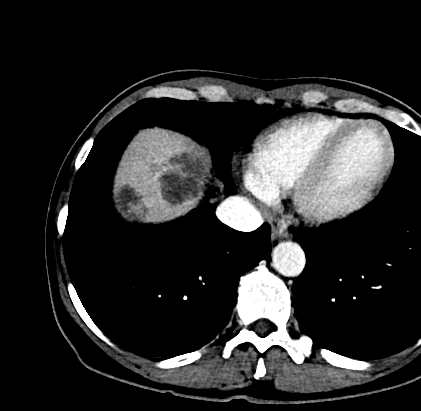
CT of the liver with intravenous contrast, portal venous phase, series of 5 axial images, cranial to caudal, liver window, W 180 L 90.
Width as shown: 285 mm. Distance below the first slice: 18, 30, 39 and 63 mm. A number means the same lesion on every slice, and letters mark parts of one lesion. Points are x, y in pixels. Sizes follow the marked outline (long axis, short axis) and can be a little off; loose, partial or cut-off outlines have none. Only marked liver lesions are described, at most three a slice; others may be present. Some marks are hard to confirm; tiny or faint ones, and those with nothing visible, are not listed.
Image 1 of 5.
This slice shows two marked liver lesions. (1) Oval hypoattenuating, poorly enhancing lesion, 38 x 25 mm, in the liver, at (181, 181). (2) Poorly enhancing, hypoattenuating focal lesion in the right hepatic lobe, at (127, 199). It is larger on the slices below. Lesion 1's attenuation is about 50 HU; the adjacent liver is about 105 HU.
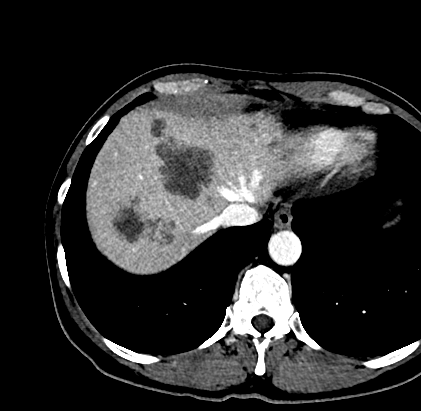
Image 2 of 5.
Four focal liver lesions are marked on this slice. (1) Rounded hypoattenuating, poorly enhancing lesion, 45 x 39 mm, in the liver, at (187, 170). (2) Hypoattenuating, poorly enhancing mass lesion, in the right hepatic lobe, at (128, 222). (3) Hypoattenuating, poorly enhancing focal lesion, 12 x 10 mm, in the liver, at (158, 127). Lesion 1 measures about 55 HU against about 115 HU in the liver around it.
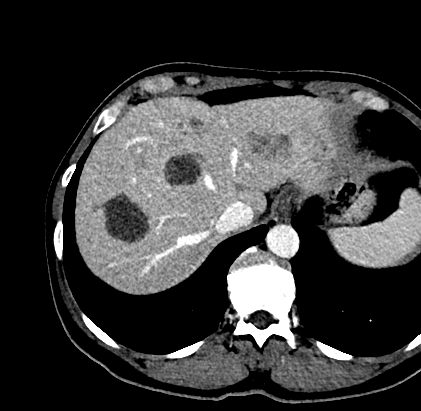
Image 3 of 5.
This slice shows four marked liver lesions. (2) 35 x 27 mm hypoattenuating mass in the right hepatic lobe, at (124, 220). (1) 28 x 23 mm round poorly enhancing, hypoattenuating focal lesion in the liver, at (186, 169). (4) Oval hypoattenuating lesion, 27 x 16 mm, in the left hepatic lobe, at (268, 146). Lesion 2 is hypoattenuating to the liver parenchyma by about 75 HU (35 versus 110 HU). It is well circumscribed.
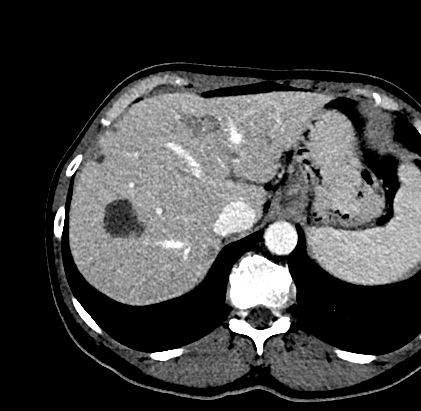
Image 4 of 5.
This slice shows three marked liver lesions. (2) Round hypoattenuating lesion, 30 x 26 mm, in the right lobe, at (120, 218). (5) Slightly hypoattenuating focal lesion in the liver, at (205, 124). (6) Hypoattenuating lesion, 8 x 6 mm, in the right hepatic lobe, toward the front, at (98, 157). At this size, lesion 6 is too small to characterize. Lesion 2 measures about 40 HU against about 110 HU in the liver around it. It is well circumscribed.
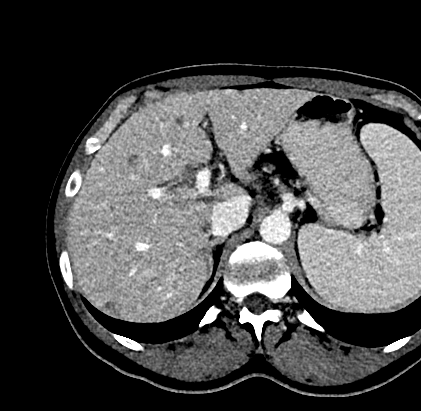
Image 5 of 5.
This slice shows at least two marked liver lesions. (7) Hypoattenuating lesion, 8 mm, in the right lobe, posteriorly, at (110, 306). (8) 6 x 4 mm hypoattenuating lesion in the right lobe, at (133, 158). At this size, lesion 8 is too small to characterize.
Conclusion: Eight marked liver lesions are seen on these slices in both lobes. The largest has a longest axial diameter of 45 mm over all slices, spans 45 mm from top to bottom and holds about 34 mL.